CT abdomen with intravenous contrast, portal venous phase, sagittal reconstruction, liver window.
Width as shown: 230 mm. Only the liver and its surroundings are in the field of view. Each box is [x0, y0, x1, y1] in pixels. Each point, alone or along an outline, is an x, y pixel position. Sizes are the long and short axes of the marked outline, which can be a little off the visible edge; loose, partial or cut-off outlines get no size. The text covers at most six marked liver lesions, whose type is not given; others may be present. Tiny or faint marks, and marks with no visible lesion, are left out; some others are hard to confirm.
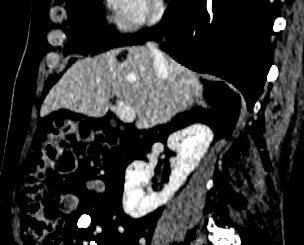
FINDINGS: There is a hypoattenuating focal lesion in the liver, measuring about 12 x 8 mm. It measures about 5 HU against about 105 HU in the liver around it. It is well defined. Its edge follows 121,49 127,49 127,56 125,60 119,62 116,58 116,55.
IMPRESSION: Hypoattenuating focal lesion in the liver, up to 1.2 cm here.